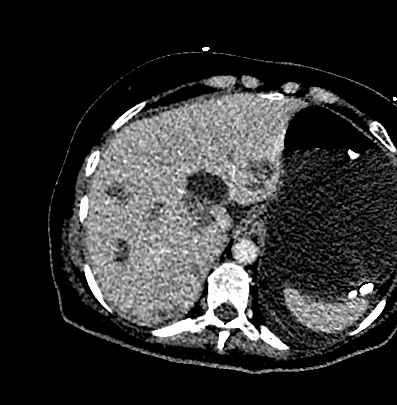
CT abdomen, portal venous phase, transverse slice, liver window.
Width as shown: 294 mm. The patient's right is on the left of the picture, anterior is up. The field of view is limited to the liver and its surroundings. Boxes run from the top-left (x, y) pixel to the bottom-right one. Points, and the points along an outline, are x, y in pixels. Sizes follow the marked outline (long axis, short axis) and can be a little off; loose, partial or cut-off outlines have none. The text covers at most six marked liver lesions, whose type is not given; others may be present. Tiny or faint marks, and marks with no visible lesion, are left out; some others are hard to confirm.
Five marked liver lesions are seen on this slice. (1) Hypoattenuating mass lesion, 42 by 33 mm, in the liver, within (184, 171) to (227, 227). (2) 25 by 20 mm hypoattenuating focal lesion mainly in the left lobe, within (247, 160) to (272, 190). (3) 18 by 14 mm oval poorly enhancing, hypoattenuating lesion in the right liver lobe, within (105, 182) to (128, 202). (4) Oval hypoattenuating, poorly enhancing focal lesion, 19 by 12 mm, in the right hepatic lobe, within (113, 239) to (129, 264). (5) Hypoattenuating lesion in the right liver lobe, toward the back, at (161, 314). It is larger on the slices below. Lesion 1's attenuation is about 30 HU; the adjacent liver is about 100 HU. It enhances only in part, measuring from about 5 to 75 HU. Its margin is well defined.